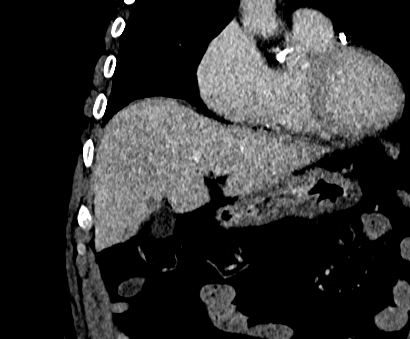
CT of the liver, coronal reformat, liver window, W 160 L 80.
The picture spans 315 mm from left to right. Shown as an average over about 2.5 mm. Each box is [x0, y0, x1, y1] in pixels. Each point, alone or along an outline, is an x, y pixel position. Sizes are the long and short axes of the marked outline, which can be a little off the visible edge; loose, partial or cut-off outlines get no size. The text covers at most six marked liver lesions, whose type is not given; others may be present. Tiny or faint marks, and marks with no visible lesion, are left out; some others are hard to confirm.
A round hypoattenuating lesion is seen in the right hepatic lobe; it measures about 10 by 9 mm on this plane. It is hypoattenuating to the liver parenchyma by about 30 HU (55 versus 85 HU). Its edge follows 149,198 153,198 157,201 156,207 150,208 146,206 146,200.